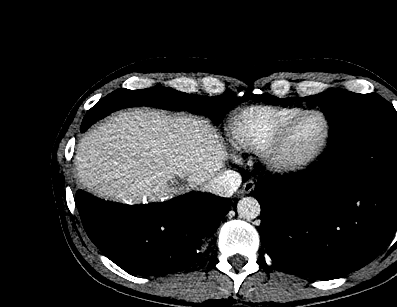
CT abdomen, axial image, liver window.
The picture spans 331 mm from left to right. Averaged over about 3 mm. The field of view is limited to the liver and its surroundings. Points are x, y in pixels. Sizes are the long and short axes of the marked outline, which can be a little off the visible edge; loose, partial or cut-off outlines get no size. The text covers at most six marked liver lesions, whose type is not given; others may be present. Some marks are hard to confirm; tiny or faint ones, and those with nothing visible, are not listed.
Description: Hypoattenuating lesion in the right lobe, about 1.8 x 1.4 cm. It measures about 55 HU against about 95 HU in the liver around it.
Conclusion: Hypoattenuating lesion in the right lobe, 1.8 cm on this slice.